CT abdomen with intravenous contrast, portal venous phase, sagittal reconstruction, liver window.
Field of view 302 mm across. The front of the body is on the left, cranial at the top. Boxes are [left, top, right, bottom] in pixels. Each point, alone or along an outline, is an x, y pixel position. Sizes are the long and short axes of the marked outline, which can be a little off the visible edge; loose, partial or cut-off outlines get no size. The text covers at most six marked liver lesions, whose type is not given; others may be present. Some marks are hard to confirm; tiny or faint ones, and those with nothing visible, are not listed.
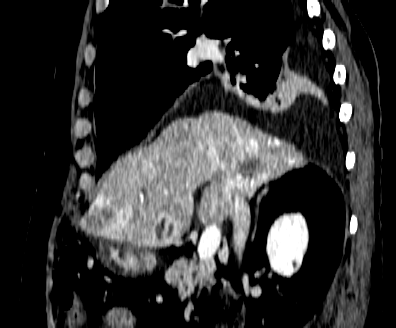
On this image: This plane shows four marked liver lesions. (1) Faintly hypoattenuating focal lesion, in the liver, at (180, 138). Only its margin lies in this plane. (2) Hypoattenuating mass in the right hepatic lobe, posteriorly, at (250, 167). (3) 23 by 17 mm ovoid hypoattenuating lesion in the left liver lobe, outline 95,207 109,207 112,213 108,225 106,227 103,227 102,230 90,230 90,228 86,225 86,218 92,212 92,210 95,209. (4) Hypoattenuating lesion in the liver, at (162, 228). This plane passes near its edge. Lesion 1's attenuation is about 110 HU; the adjacent liver is about 125 HU.
IMPRESSION: Multiple liver lesions in both lobes. All are hypoattenuating to the liver.